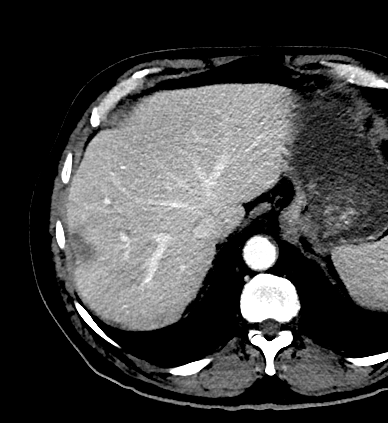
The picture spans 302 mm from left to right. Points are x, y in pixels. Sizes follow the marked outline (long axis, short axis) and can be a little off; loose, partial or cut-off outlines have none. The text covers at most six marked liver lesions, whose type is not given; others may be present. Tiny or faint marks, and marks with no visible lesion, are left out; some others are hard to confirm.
Portal venous abdominal CT, axial image, narrow liver window (level 70, width 160 HU).
A rounded hypoattenuating lesion is seen in the right hepatic lobe. This slice passes near its upper end. It is hypoattenuating to the liver parenchyma by about 35 HU (60 versus 95 HU). Location on the image: (80, 251).